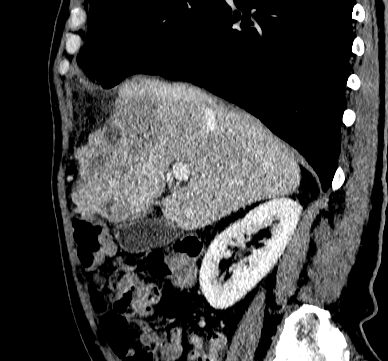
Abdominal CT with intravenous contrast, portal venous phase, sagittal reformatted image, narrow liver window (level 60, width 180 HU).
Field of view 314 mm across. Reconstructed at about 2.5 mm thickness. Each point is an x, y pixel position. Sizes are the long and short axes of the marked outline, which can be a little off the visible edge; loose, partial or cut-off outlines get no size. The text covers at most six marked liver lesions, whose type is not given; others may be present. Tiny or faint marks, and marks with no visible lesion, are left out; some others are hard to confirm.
Large lobulated hypoattenuating mass in the liver. It is hypoattenuating to the liver parenchyma by about 20 HU (60 versus 80 HU). Its outline is notched, as when neighboring lesions touch. Position: (136, 125).